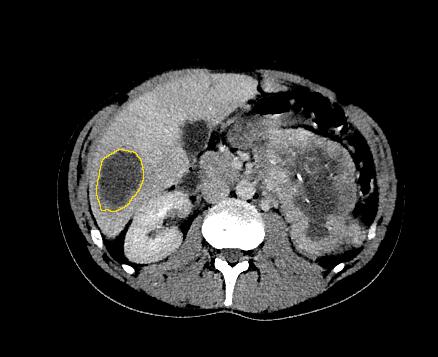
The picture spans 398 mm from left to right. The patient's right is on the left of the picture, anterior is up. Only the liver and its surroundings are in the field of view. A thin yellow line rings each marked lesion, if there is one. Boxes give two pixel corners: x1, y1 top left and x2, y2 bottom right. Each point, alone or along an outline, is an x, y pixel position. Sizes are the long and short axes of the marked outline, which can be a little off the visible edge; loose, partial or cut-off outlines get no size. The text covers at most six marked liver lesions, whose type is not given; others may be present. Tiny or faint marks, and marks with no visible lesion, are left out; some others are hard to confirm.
Abdominal CT, transverse slice, liver window, W 150 L 60.
On this image: There is an ovoid hypoattenuating mass in the right lobe, measuring about 5.9 x 4.0 cm. It is hypoattenuating to the liver parenchyma by about 45 HU (30 versus 75 HU).
Summary: Ovoid hypoattenuating mass in the right lobe, up to 5.9 cm here.